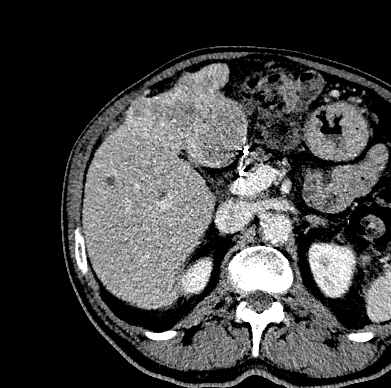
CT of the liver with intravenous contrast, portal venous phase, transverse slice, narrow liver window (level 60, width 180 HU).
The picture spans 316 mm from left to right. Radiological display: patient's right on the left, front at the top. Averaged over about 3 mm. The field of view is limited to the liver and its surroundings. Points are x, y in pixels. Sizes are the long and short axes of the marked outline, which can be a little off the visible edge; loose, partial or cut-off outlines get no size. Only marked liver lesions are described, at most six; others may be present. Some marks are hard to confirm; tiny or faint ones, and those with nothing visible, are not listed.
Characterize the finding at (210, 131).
Large lobulated nearly isoattenuating mass in the liver. It may consist of adjoining lesions.
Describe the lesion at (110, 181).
Hypoattenuating focal lesion in the right lobe. It is larger on the slices above.